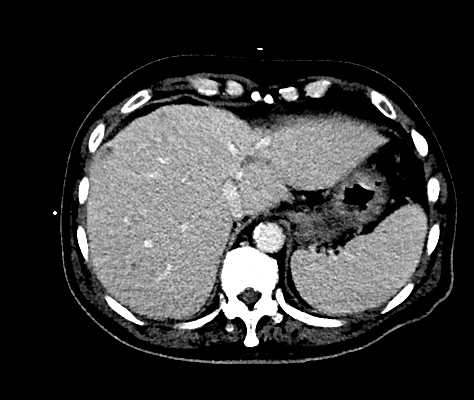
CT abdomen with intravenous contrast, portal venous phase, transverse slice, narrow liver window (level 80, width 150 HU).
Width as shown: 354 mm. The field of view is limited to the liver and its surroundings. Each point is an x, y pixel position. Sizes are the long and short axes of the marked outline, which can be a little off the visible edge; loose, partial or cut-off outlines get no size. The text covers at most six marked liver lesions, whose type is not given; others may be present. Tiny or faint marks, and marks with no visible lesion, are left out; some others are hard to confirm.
{"findings": "This slice shows a hypoattenuating lesion in the right liver lobe, toward the front, about 9 x 7 mm.", "position": "(107, 151).", "impression": "Hypoattenuating lesion in the right liver lobe, up to 9 mm here."}